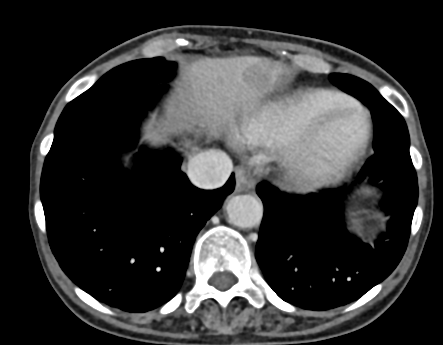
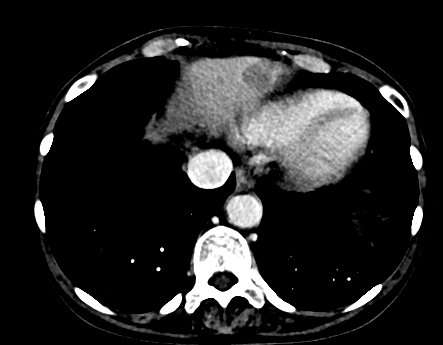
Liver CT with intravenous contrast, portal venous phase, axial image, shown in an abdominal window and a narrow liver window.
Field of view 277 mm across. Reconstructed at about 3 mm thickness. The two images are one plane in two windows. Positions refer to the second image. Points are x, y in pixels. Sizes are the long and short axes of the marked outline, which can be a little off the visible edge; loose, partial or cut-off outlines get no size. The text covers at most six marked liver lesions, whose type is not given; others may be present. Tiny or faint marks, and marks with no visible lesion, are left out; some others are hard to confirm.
Description: Mildly hypoattenuating lesion in the left hepatic lobe, about 2.0 x 1.9 cm. Its attenuation is about 85 HU; the adjacent liver is about 100 HU.
Summary: Mildly hypoattenuating lesion in the left hepatic lobe, 2.0 cm on this slice.